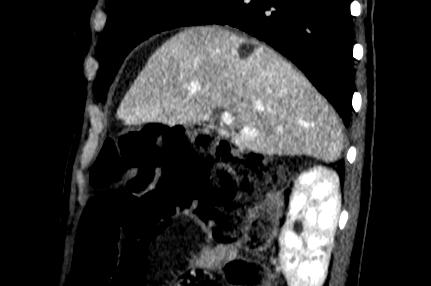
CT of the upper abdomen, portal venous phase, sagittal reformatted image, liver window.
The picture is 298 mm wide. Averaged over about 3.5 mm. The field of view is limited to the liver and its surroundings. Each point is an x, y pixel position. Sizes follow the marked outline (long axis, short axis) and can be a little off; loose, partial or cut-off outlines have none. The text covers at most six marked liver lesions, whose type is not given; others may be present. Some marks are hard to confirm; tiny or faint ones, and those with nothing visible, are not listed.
A hypoattenuating, poorly enhancing focal lesion is seen in the right hepatic lobe; it measures about 13 x 11 mm on this plane. It is hypoattenuating to the liver parenchyma by about 80 HU (50 versus 130 HU). It is well defined. Position: (246, 49).